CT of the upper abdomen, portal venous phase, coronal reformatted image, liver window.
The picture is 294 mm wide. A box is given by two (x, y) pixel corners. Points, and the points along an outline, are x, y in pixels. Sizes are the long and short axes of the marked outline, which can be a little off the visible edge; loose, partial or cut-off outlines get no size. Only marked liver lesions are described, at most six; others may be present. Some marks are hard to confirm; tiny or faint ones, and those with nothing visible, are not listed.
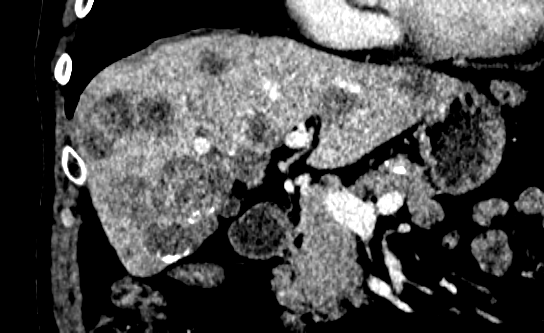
Findings: There are seven marked areas on this plane; they are parts of five liver lesions. (1a) Large lobulated hypoattenuating part, mostly in the right hepatic lobe, abutting the liver capsule, at (172, 214). (1b) Lobulated hypoattenuating part in the right lobe, 54 by 31 mm overall, outline (110, 91) (127, 92) (134, 100) (150, 98) (151, 96) (161, 96) (167, 100) (173, 115) (172, 134) (165, 138) (146, 138) (145, 136) (136, 134) (122, 141) (115, 151) (105, 158) (94, 158) (87, 154) (82, 149) (79, 141) (79, 120) (94, 96) (99, 96). (2) 23 by 21 mm round hypoattenuating lesion in the left lobe, outline (330, 87) (337, 87) (338, 89) (353, 92) (358, 100) (358, 108) (342, 127) (329, 123) (321, 112) (320, 100) (322, 94). (3) 22 by 19 mm rounded hypoattenuating, poorly enhancing lesion in the left liver lobe, outline (411, 67) (422, 68) (430, 72) (435, 78) (434, 93) (427, 103) (412, 103) (398, 88) (398, 81) (402, 77) (404, 70). (4) Round hypoattenuating, poorly enhancing lesion, in the liver, at (212, 63). Only its margin lies in this plane. (5) 17 by 14 mm hypoattenuating, poorly enhancing lesion in the liver, outline (258, 116) (267, 120) (270, 124) (272, 138) (267, 145) (256, 145) (248, 136) (250, 122). Part 1a's attenuation is about 70 HU; the adjacent liver is about 100 HU. It shows heterogeneous contrast enhancement, from about 45 to 100 HU. It may consist of adjoining lesions.
IMPRESSION: Multiple liver lesions in both lobes. All are hypoattenuating to the liver.